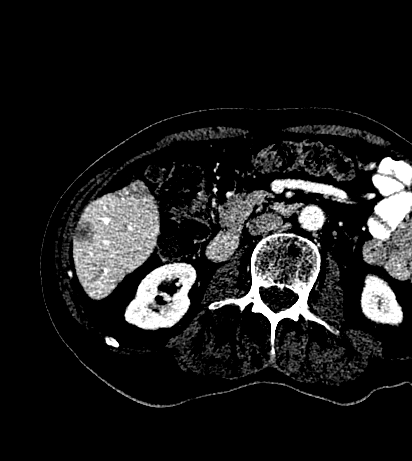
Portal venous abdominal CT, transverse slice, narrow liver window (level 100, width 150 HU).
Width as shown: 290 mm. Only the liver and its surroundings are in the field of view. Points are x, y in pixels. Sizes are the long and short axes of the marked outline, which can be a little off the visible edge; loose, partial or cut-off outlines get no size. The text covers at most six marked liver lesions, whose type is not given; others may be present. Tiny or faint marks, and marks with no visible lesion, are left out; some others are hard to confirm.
Description: A round hypoattenuating lesion is seen in the right lobe; it measures about 14 x 12 mm on this slice. It is hypoattenuating to the liver parenchyma by about 50 HU (80 versus 130 HU). It lies at (84, 232).
Impression: Round hypoattenuating lesion in the right lobe, 1.4 cm on this slice.